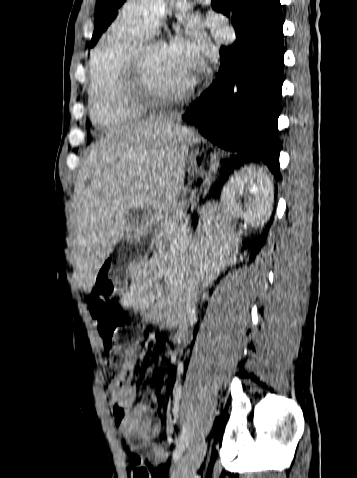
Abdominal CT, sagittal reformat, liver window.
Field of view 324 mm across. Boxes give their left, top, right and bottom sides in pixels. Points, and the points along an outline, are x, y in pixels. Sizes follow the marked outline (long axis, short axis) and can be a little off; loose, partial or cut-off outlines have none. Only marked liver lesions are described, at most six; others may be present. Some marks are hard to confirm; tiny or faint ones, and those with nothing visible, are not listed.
- Findings: Two marked liver lesions are seen on this plane. (1) Hypoattenuating lesion, 28 by 20 mm, in the left lobe, within left=124, top=207, right=153, bottom=228. (2) Hypoattenuating lesion, 6 by 4 mm, in the left liver lobe, within left=84, top=181, right=89, bottom=184. At this size, lesion 2 is too small to characterize.
- Appearance: Lesion 1 measures about 55 HU against about 75 HU in the liver around it.
- Impression: Multiple liver lesions in the left lobe, up to 2.8 cm here.